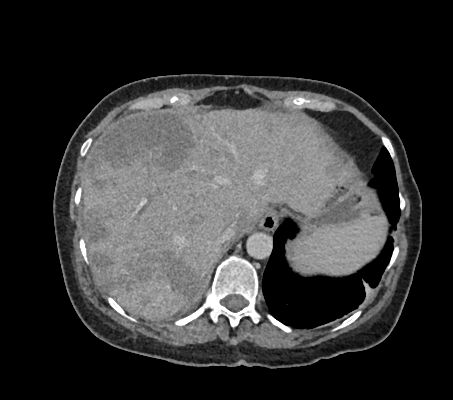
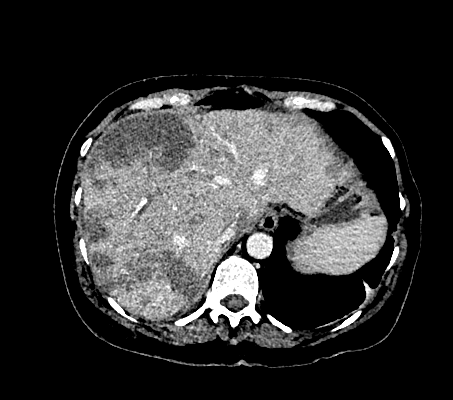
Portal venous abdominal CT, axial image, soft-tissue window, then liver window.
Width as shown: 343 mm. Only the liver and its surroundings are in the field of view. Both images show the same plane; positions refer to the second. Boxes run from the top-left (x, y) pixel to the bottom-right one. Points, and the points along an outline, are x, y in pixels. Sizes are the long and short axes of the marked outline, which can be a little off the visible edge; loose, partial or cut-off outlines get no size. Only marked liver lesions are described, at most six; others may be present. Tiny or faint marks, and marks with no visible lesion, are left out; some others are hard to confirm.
On this image: This slice shows seven marked areas, which belong to three liver lesions. (1a) Poorly enhancing, hypoattenuating part, 8.1 x 4.6 cm, in the liver, outline 157,112 178,114 188,126 192,135 193,147 190,152 190,159 185,165 173,171 159,171 150,167 143,158 139,158 128,164 112,166 107,163 101,163 94,168 91,166 90,162 95,145 113,125 126,118. (1b) Hypoattenuating part, 6.9 x 2.6 cm overall, mostly in the right hepatic lobe, outline 159,248 171,252 203,282 203,286 200,292 195,297 190,299 185,297 173,289 166,279 159,277 152,277 147,280 137,282 131,287 112,283 114,278 123,274 126,271 127,265 129,263 142,254. (1c) 2.8 x 2.3 cm round poorly enhancing, hypoattenuating part in the right liver lobe, outline 92,209 108,211 112,214 112,216 105,224 108,232 107,235 93,242 87,239 84,225 85,214 87,211. (1d) Ovoid poorly enhancing, hypoattenuating part, 1.8 x 1.3 cm, in the right liver lobe, posteriorly, outline 93,252 105,253 111,258 112,264 109,267 103,269 94,267 90,262 90,255. (2) Hypoattenuating lesion in the liver, at (243, 220). (1e) 0.7 cm hypoattenuating part in the right hepatic lobe, outline 97,180 103,183 102,187 98,188 95,185 95,182. Part 1a measures about 40 HU against about 75 HU in the liver around it.
Conclusion: Multiple liver lesions, up to 8.1 cm here. All are hypoattenuating to the liver.